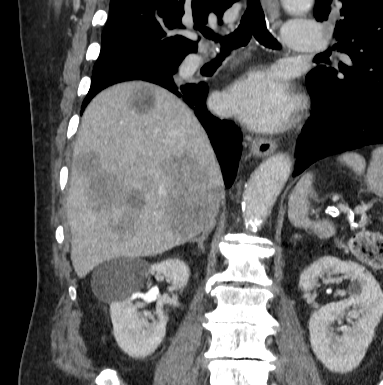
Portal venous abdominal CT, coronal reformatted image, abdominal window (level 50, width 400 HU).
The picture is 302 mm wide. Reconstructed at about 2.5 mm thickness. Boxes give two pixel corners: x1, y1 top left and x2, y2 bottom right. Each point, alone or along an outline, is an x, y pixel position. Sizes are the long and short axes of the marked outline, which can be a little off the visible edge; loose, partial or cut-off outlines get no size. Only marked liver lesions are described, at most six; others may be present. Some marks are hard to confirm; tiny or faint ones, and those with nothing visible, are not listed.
{"findings": "This plane shows three marked areas, which belong to two liver lesions. (1a) Hypoattenuating part, 70 x 45 mm, mainly in the right lobe, subcapsular, outline 185,151 194,153 209,167 213,180 221,186 223,194 217,205 212,225 208,230 199,235 182,239 181,237 174,235 166,222 164,208 167,188 166,181 160,169 160,163 163,158 169,155 177,155 178,153. (1b) Hypoattenuating part in the right lobe, 78 x 50 mm overall, outline 89,151 98,153 105,170 134,181 142,176 152,180 151,187 144,195 144,204 137,212 136,230 123,240 119,240 111,230 109,215 94,211 91,207 87,195 89,180 75,169 75,157. (2) 25 x 22 mm rounded hypoattenuating, poorly enhancing lesion in the right lobe, abutting the liver capsule, outline 142,84 152,86 155,91 155,105 151,111 147,113 138,113 134,111 130,107 128,102 129,96 134,87.", "appearance": "Part 1a is hypoattenuating to the liver parenchyma by about 30 HU (65 versus 95 HU).", "impression": "Multiple liver lesions in the right lobe, up to 7.8 cm here. All are hypoattenuating to the liver."}